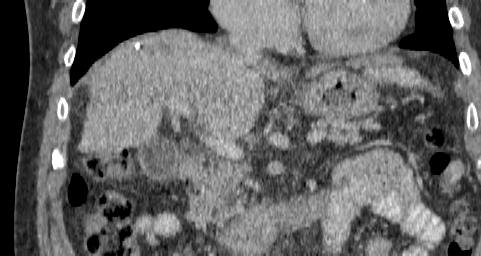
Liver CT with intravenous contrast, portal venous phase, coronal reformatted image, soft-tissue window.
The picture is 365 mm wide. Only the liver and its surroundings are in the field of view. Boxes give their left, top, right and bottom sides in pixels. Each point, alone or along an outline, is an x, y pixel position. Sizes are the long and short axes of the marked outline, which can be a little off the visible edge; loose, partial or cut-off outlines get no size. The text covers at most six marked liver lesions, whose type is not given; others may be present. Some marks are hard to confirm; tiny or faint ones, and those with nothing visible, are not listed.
On this image: There is an oval hypoattenuating lesion in the liver, measuring about 1.0 x 0.7 cm. Its attenuation is about 35 HU; the adjacent liver is about 75 HU. Its bounding box is left=159, top=42, right=169, bottom=52.
IMPRESSION: Oval hypoattenuating lesion in the liver, up to 1.0 cm here.